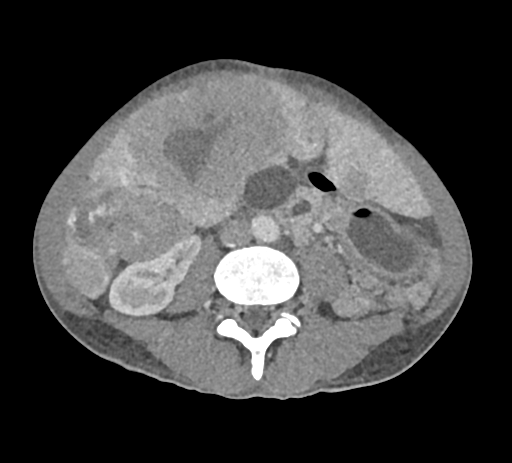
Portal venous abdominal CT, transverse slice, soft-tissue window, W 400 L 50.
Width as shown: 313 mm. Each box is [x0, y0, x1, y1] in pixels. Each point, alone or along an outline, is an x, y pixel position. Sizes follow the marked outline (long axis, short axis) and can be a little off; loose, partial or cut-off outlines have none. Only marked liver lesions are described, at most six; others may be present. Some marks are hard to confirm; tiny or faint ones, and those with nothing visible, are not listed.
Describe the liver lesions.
At least three marked liver lesions are seen on this slice. (1) 97 x 74 mm oval hypoattenuating lesion in the liver, outline 218,79 256,90 274,109 279,109 287,127 281,148 263,165 250,171 237,190 223,199 206,197 185,187 169,188 163,178 134,156 129,132 143,112 162,97 194,93. (2) 76 x 41 mm oval hypoattenuating lesion in the right liver lobe, outline 85,180 95,180 106,188 120,187 137,194 142,194 152,200 165,202 175,206 189,224 187,235 163,254 149,260 138,260 125,256 121,253 117,243 113,239 97,248 77,243 67,230 67,209 69,198 74,188. (3) 17 x 16 mm rounded hypoattenuating lesion in the left lobe, outline 351,170 360,170 367,176 368,182 366,189 360,196 356,196 350,188 344,188 344,177.
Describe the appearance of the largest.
Lesion 1 is hypoattenuating to the liver parenchyma by about 30 HU (75 versus 105 HU). It enhances only in part, measuring from about 30 to 95 HU.